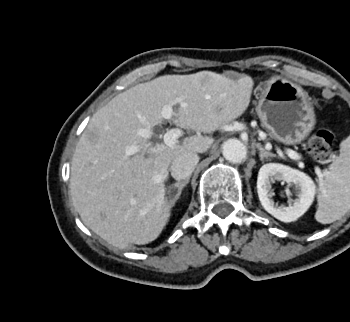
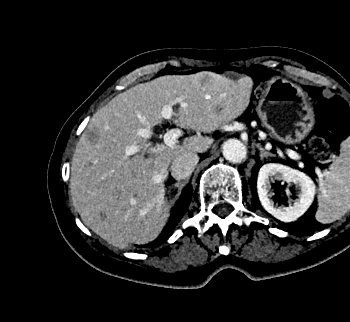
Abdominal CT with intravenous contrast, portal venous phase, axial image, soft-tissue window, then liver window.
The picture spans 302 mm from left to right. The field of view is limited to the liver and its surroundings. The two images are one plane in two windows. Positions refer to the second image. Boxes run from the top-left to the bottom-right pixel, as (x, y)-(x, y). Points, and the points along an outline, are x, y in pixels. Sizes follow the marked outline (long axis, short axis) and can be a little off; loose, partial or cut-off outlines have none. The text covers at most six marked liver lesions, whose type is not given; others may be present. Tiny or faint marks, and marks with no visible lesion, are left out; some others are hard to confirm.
{"findings": "At least six marked liver lesions are seen on this slice. (1) Rounded hypoattenuating lesion, 1.4 x 1.2 cm, in the right lobe, within (86, 129)-(99, 143). (2) 1.2 x 1.1 cm rounded hypoattenuating focal lesion in the left liver lobe, within (201, 74)-(213, 85). (3) 0.8 cm hypoattenuating focal lesion in the liver, within (214, 105)-(223, 113). (4) 0.7 cm hypoattenuating lesion in the right lobe, posteriorly, within (99, 212)-(106, 219). (5) Hypoattenuating lesion in the left hepatic lobe, at (234, 77). (6) 0.3 cm hypoattenuating lesion in the right hepatic lobe, within (89, 163)-(91, 165). At this size, lesions 3, 4 and 6 are too small to characterize.", "appearance": "Lesion 1's attenuation is about 90 HU; the adjacent liver is about 115 HU.", "impression": "Multiple liver lesions in both lobes, up to 1.4 cm here. All are hypoattenuating to the liver."}